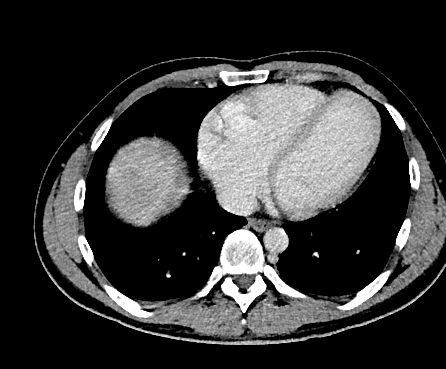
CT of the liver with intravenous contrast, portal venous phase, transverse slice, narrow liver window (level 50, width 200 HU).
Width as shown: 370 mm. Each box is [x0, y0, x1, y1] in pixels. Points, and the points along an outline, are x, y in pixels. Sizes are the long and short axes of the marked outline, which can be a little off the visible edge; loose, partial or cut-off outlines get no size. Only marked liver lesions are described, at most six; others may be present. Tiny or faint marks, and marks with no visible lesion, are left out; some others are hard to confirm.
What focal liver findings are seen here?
There is a large hypoattenuating lesion mostly in the right hepatic lobe.
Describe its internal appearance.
Its attenuation is about 75 HU; the adjacent liver is about 100 HU.
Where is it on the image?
Position: (143, 175).